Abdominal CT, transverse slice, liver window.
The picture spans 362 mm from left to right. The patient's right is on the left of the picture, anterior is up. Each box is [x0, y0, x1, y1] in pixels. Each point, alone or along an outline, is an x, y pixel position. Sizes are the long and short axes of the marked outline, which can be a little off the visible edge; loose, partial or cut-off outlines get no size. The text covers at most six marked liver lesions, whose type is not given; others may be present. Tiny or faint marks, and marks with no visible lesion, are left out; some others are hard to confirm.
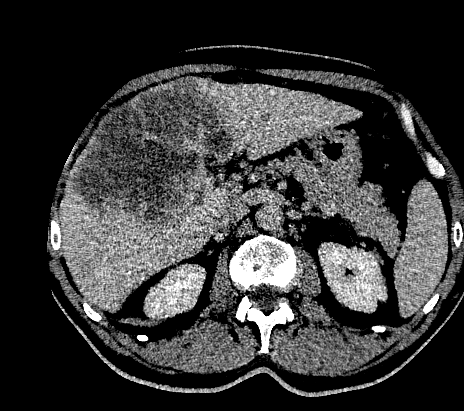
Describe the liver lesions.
There is a hypoattenuating lesion mostly in the right hepatic lobe, measuring about 132 x 98 mm.
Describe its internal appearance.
It is hypoattenuating to the liver parenchyma by about 35 HU (40 versus 75 HU).
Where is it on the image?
It lies within [71, 80, 231, 227].